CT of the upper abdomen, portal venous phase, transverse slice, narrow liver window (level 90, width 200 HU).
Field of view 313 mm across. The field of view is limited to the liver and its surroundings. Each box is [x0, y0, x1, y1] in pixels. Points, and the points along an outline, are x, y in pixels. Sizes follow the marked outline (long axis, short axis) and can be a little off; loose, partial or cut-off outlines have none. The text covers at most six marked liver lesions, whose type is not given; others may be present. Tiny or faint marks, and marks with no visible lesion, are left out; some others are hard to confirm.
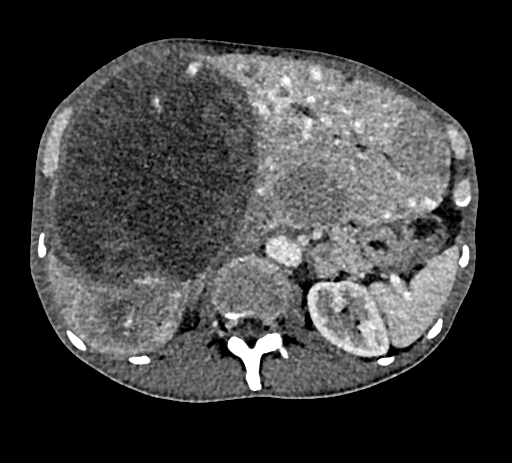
This slice shows three marked areas, which belong to two liver lesions. (1a) Large hypoattenuating part, in the liver, at (157, 175). (2) Rounded hypoattenuating lesion, 39 x 35 mm, in the left lobe, within [390, 116, 445, 176]. (1b) Hypoattenuating part in the left hepatic lobe, at (289, 130). Part 1a measures about 45 HU against about 100 HU in the liver around it. It enhances only in part, measuring from about 20 to 85 HU. It could be a cluster of lesions or two adjacent lesions that have merged.